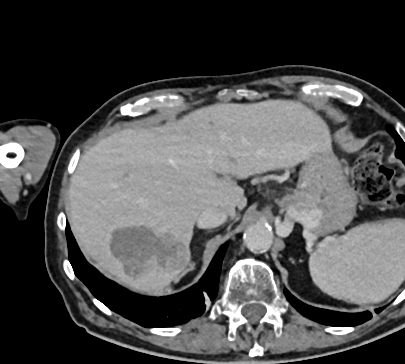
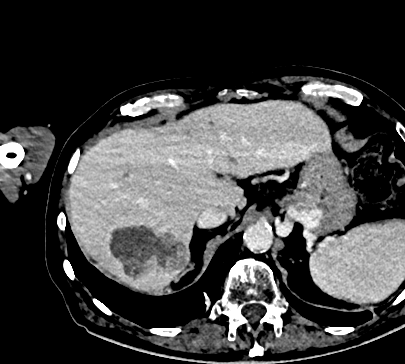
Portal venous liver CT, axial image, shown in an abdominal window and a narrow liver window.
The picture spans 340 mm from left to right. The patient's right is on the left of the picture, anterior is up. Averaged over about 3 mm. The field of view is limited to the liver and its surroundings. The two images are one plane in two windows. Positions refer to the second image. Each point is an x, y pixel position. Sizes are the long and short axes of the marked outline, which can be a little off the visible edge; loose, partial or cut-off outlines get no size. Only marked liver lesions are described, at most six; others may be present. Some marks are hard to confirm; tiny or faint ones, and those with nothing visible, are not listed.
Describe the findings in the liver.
Hypoattenuating, poorly enhancing mass lesion in the right liver lobe, about 67 x 43 mm.
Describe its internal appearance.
It is hypoattenuating to the liver parenchyma by about 50 HU (50 versus 100 HU).